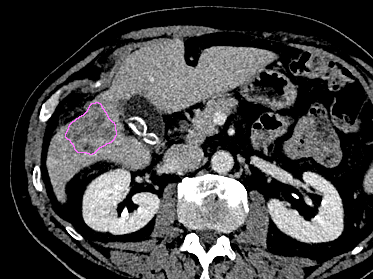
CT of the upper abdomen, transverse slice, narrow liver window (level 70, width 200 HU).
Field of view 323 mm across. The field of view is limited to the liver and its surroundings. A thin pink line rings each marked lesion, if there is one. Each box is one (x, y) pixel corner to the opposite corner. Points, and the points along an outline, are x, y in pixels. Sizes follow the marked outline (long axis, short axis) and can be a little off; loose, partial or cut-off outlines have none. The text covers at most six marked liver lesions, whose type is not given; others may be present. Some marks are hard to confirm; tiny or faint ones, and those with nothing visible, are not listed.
A mildly hypoattenuating mass lesion is seen in the right lobe; it measures about 45 x 38 mm on this slice. It measures about 65 HU against about 80 HU in the liver around it.